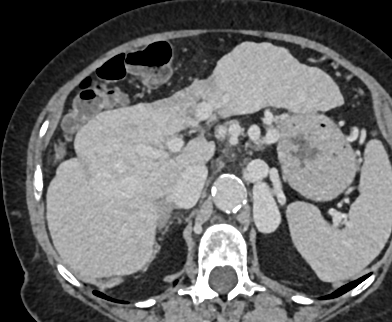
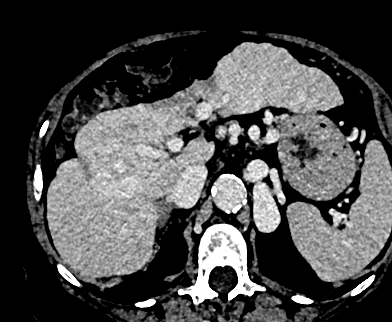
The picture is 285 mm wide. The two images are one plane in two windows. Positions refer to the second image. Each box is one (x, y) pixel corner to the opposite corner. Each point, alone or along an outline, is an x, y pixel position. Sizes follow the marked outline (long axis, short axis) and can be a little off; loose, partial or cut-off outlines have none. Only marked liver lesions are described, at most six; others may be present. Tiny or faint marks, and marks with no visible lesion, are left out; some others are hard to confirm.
CT of the liver, transverse slice, soft-tissue window, then liver window.
- Findings: Hypoattenuating lesion in the left liver lobe.
- Appearance: It measures about 85 HU against about 115 HU in the liver around it.
- Position: (209, 87).
- Impression: Hypoattenuating lesion in the left liver lobe on this slice.